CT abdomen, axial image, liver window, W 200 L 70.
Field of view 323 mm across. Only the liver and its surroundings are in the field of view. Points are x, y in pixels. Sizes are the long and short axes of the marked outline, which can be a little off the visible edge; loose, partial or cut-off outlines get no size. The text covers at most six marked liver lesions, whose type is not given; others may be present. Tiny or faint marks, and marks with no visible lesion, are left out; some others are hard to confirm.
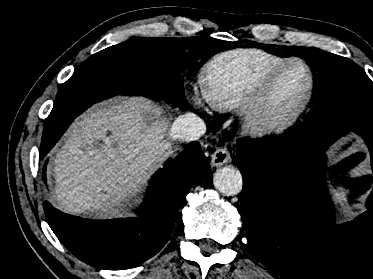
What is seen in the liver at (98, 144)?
Hypoattenuating lesion in the right lobe. It is hypoattenuating to the liver parenchyma by about 30 HU (55 versus 85 HU).
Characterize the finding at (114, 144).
Hypoattenuating lesion in the right lobe, about 6 mm. At this size it is too small to characterize.
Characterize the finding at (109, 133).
Hypoattenuating lesion in the right hepatic lobe, about 5 mm. At this size it is too small to characterize.